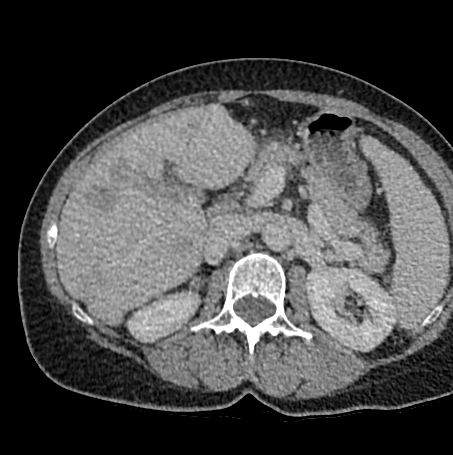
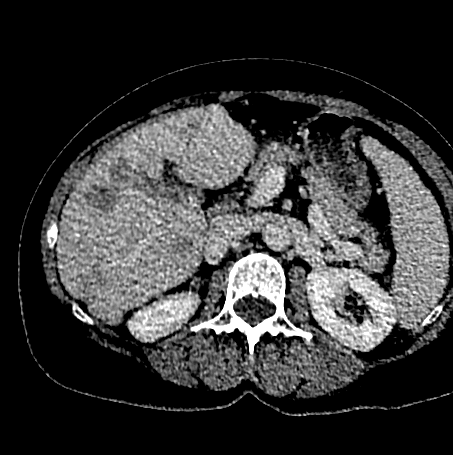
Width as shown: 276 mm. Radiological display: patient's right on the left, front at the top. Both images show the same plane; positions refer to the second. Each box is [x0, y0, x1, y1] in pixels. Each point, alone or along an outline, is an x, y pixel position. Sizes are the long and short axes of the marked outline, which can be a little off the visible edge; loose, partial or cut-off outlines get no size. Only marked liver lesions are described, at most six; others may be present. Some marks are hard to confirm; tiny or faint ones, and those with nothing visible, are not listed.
CT abdomen with intravenous contrast, portal venous phase, transverse slice, soft-tissue window, then liver window.
- Findings: This slice shows at least three marked liver lesions. (1) Hypoattenuating lesion in the right liver lobe, at (105, 197). It is larger on the slices above. (2) Hypoattenuating lesion, in the right liver lobe, at (182, 246). (3) Hypoattenuating focal lesion in the liver, at (193, 126). This slice passes near its lower end.
- Appearance: Lesion 1's attenuation is about 65 HU; the adjacent liver is about 90 HU. It could be a cluster of lesions or two adjacent lesions that have merged.
- Impression: Multiple liver lesions. All are hypoattenuating to the liver.